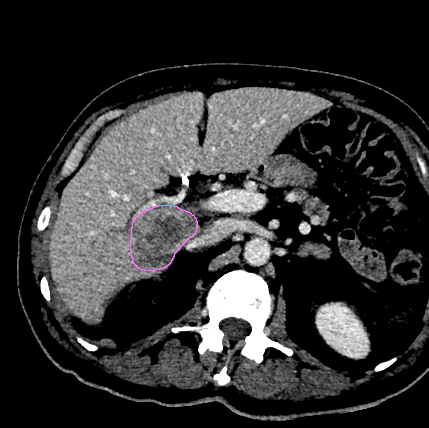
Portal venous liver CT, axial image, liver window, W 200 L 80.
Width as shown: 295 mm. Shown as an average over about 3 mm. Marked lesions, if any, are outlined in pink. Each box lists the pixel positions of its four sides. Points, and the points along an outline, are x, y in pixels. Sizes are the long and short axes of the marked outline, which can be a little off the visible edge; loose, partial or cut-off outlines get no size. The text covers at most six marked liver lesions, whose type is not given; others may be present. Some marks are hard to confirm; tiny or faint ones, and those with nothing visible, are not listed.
Findings: There is an oval hypoattenuating mass lesion mainly in the right lobe, measuring about 52 x 38 mm. It measures about 60 HU against about 90 HU in the liver around it. It is partially enhancing, ranging from about 35 to 90 HU.
IMPRESSION: Oval hypoattenuating mass lesion, 5.2 cm, mainly in the right lobe.